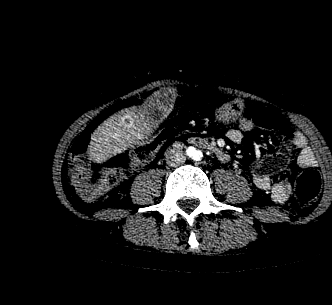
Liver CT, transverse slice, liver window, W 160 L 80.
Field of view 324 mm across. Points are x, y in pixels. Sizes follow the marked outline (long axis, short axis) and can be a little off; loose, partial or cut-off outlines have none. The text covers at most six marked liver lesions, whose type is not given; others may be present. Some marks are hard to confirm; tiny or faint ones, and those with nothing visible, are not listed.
Description: This slice shows two marked liver lesions. (1) 37 x 24 mm oval hypoattenuating lesion in the liver, at (157, 106). (2) Faintly hypoattenuating lesion, 8 mm, in the right liver lobe, at (127, 120). Lesion 2 is too small to characterize. Lesion 1 is hypoattenuating to the liver parenchyma by about 40 HU (50 versus 90 HU).
IMPRESSION: Multiple liver lesions, up to 3.7 cm here.